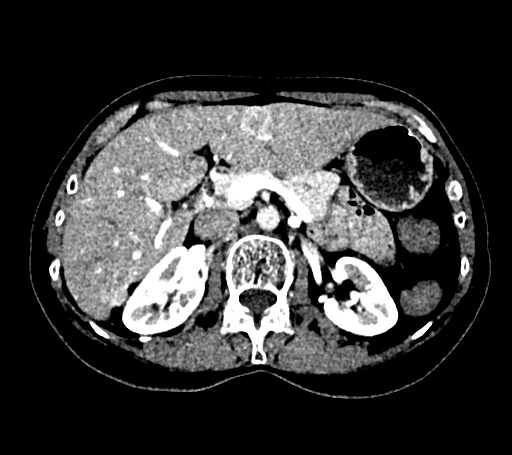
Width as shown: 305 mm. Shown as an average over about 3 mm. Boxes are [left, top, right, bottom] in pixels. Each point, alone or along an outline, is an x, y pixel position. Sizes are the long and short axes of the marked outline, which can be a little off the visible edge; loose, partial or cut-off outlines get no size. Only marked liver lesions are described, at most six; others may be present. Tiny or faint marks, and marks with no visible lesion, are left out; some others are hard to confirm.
Portal venous CT of the liver, transverse slice, liver window, W 180 L 80.
This slice shows a nearly isoattenuating focal lesion in the left lobe. Its attenuation is about 115 HU; the adjacent liver is about 110 HU. It lies at (256, 118).